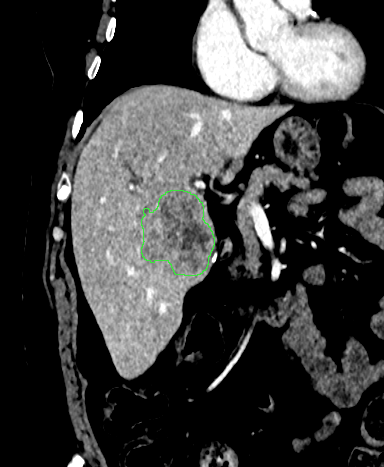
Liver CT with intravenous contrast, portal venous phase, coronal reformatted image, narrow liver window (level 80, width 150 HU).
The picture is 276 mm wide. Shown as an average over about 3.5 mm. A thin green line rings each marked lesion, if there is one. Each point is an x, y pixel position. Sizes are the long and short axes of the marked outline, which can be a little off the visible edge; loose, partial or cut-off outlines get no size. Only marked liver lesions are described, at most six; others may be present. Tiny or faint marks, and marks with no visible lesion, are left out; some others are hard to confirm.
Findings: A hypoattenuating lesion is seen in the liver; it measures about 63 by 52 mm on this plane. It is hypoattenuating to the liver parenchyma by about 20 HU (75 versus 95 HU). It enhances unevenly, from about 45 to 100 HU.
Conclusion: Hypoattenuating lesion in the liver, up to 6.3 cm here.